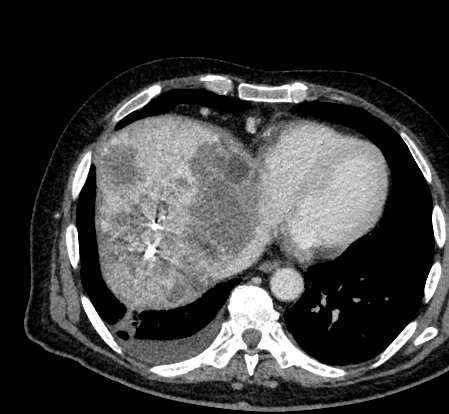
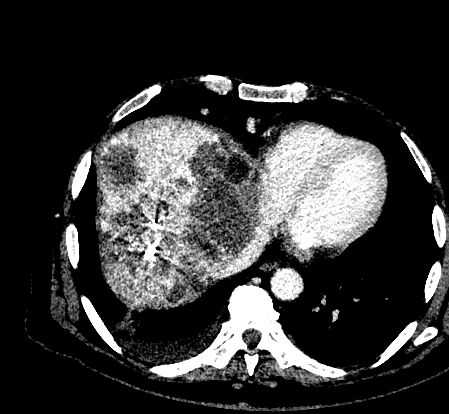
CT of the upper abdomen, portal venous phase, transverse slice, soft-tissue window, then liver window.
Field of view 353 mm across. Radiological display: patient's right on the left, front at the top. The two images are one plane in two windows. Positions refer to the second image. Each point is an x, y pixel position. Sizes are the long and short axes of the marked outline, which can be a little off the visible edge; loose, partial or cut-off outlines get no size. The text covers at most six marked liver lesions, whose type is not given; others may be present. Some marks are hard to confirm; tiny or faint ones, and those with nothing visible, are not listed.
FINDINGS: One marked liver lesion appears as three separate parts on this slice. (1a) Large lobulated hypoattenuating part in the liver, subcapsular, at (152, 255). (1b) Round hypoattenuating, poorly enhancing part, 39 by 38 mm, in the right liver lobe, at (118, 168). (1c) 10 by 8 mm hypoattenuating, poorly enhancing part in the liver, at (182, 181). Part 1a is hypoattenuating to the liver parenchyma by about 45 HU (70 versus 115 HU). It is heterogeneous, ranging from about 25 to 130 HU. It could be a cluster of lesions or two adjacent lesions that have merged. A markedly hyperattenuating focus of over 1000 HU lies within it.